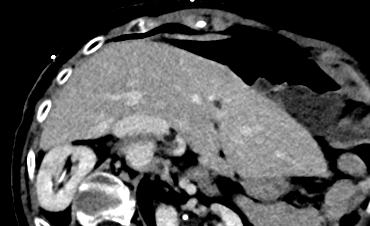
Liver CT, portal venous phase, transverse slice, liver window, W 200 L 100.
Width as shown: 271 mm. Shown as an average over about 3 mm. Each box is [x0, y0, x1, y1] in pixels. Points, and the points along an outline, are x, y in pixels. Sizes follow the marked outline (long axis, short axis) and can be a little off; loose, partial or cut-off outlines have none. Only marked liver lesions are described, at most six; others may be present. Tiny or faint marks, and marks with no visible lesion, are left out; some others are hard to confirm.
On this image: A hypoattenuating lesion is seen in the left liver lobe; it measures about 7 mm on this slice. At this size it is too small to characterize. It lies within [213, 100, 221, 108].
IMPRESSION: Hypoattenuating lesion in the left liver lobe, up to 7 mm here.